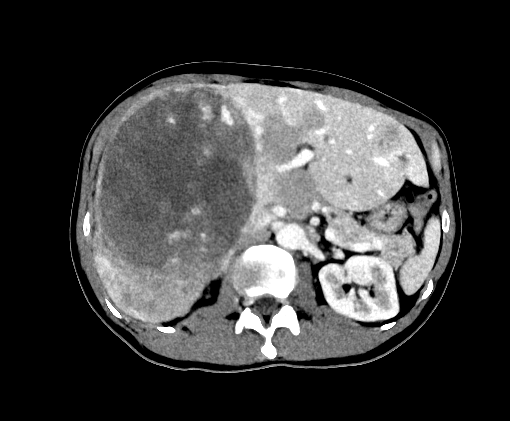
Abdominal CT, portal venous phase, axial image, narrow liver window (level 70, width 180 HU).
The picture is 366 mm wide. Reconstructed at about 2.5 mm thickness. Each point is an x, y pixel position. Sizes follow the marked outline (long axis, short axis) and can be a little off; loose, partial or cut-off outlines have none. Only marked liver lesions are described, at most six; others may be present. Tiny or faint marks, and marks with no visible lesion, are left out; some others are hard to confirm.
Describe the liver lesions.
This slice shows at least five marked liver lesions. (1) 13.7 x 11.2 cm hypoattenuating, poorly enhancing lesion in the liver, at (177, 190). (2) Lobulated hypoattenuating mass lesion in the left hepatic lobe, 5.1 x 3.5 cm overall, at (279, 141). (3) 3.0 x 2.9 cm hypoattenuating lesion in the liver, at (294, 189). (4) Hypoattenuating lesion in the left lobe, at (390, 134). This slice passes near its lower end. (5) 0.5 cm hypoattenuating lesion in the left liver lobe, at (349, 179). At this size, lesion 5 is too small to characterize.
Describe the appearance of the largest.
Lesion 1 is hypoattenuating to the liver parenchyma by about 35 HU (50 versus 85 HU).